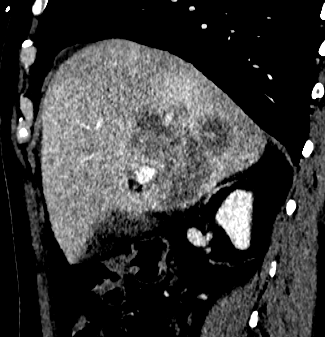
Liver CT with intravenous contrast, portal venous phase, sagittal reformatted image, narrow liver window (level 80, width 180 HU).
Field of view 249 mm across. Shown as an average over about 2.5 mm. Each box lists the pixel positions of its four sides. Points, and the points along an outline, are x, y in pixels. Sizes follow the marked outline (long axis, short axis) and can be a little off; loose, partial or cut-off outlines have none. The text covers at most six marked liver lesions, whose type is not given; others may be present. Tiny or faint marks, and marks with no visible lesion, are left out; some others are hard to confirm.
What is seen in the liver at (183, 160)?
Lobulated hypoattenuating lesion in the liver, about 83 x 76 mm overall. Its attenuation is about 60 HU; the adjacent liver is about 95 HU. It is partially enhancing, ranging from about 35 to 95 HU. It may consist of adjoining lesions.
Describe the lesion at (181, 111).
Hypoattenuating lesion in the right liver lobe. Only its margin lies in this plane.